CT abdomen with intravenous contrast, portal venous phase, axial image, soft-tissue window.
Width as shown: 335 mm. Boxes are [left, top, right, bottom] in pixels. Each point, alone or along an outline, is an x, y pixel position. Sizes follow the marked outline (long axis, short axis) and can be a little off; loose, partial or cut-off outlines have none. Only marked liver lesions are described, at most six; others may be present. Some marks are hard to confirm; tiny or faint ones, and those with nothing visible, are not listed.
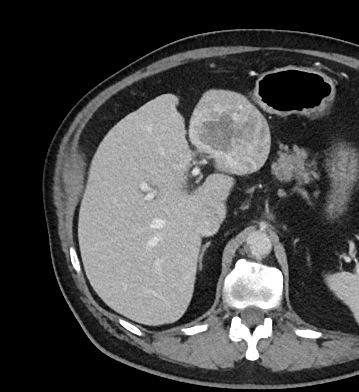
There is a large hypoattenuating lesion mainly in the left lobe, abutting the liver capsule. It is hypoattenuating to the liver parenchyma by about 30 HU (90 versus 120 HU). It shows heterogeneous contrast enhancement, from about 50 to 130 HU. Location on the image: (245, 135).